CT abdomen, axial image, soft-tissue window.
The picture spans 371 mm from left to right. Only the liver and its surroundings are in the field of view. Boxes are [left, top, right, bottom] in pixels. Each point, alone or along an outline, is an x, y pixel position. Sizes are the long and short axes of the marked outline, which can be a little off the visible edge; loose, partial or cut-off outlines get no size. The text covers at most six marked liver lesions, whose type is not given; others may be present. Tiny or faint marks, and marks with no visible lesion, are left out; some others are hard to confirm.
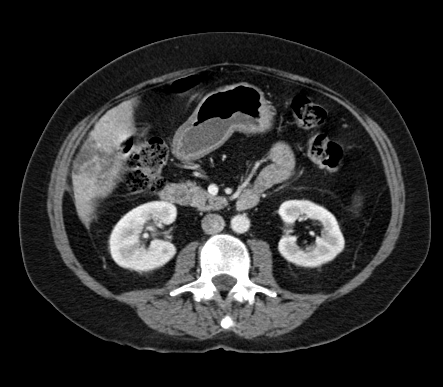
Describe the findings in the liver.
This slice shows a hypoattenuating mass in the right liver lobe, subcapsular. This slice passes near its lower end.
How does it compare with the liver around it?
It measures about 55 HU against about 105 HU in the liver around it. Its attenuation is heterogeneous, from about 20 to 90 HU.
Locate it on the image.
Location on the image: (95, 163).